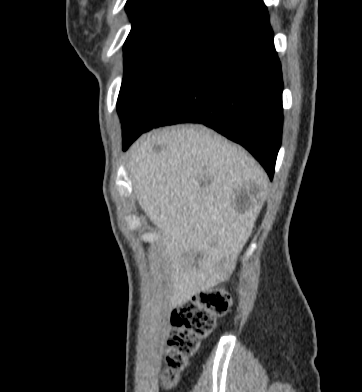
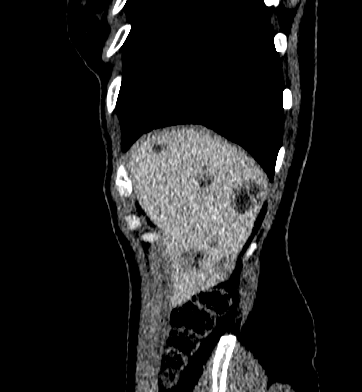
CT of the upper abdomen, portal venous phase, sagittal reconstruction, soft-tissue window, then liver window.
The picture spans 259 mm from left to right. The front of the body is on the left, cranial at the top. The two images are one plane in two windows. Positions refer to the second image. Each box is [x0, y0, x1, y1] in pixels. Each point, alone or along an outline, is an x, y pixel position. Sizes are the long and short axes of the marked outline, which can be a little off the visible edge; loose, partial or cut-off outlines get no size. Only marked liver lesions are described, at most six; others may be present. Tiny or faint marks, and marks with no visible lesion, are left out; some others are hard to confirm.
This plane shows five marked areas, which belong to four liver lesions. (1a) Hypoattenuating part, 2.6 x 1.9 cm, in the right hepatic lobe, toward the back, within [231, 180, 258, 214]. (1b) Hypoattenuating part, in the right hepatic lobe, at (206, 182). (2) 1.6 x 1.4 cm round hypoattenuating, poorly enhancing lesion in the right hepatic lobe, within [182, 250, 203, 268]. (3) Round hypoattenuating focal lesion, 1.3 x 1.1 cm, in the right liver lobe, toward the back, subcapsular, within [217, 257, 232, 272]. (4) Hypoattenuating lesion, 1.0 x 0.8 cm, in the right lobe, within [151, 144, 164, 154]. Part 1a measures about 40 HU against about 95 HU in the liver around it. It is partially enhancing, ranging from about 15 to 75 HU.